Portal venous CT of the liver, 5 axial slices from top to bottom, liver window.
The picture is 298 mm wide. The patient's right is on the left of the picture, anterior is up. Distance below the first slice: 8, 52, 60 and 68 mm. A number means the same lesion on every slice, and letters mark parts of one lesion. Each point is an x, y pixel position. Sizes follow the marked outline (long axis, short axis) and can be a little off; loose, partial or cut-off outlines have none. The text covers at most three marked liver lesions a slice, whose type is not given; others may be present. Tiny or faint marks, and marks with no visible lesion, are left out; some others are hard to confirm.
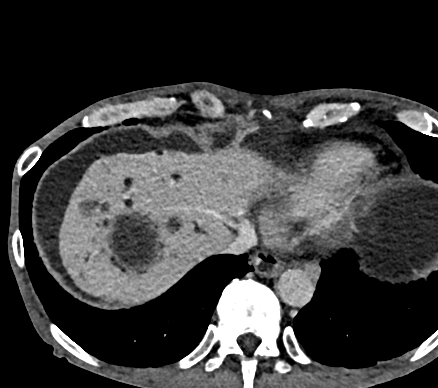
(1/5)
One marked liver lesion appears as three separate parts on this slice. (1a) 41 by 39 mm rounded hypoattenuating part in the right liver lobe, at (134, 243). (1b) Hypoattenuating, poorly enhancing part in the right hepatic lobe, at (88, 207). (1c) 10 by 10 mm hypoattenuating part in the liver, at (173, 224). Part 1a measures about 30 HU against about 95 HU in the liver around it.
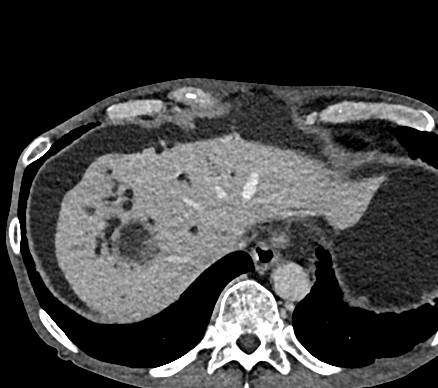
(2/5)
One marked liver lesion appears as two separate parts on this slice. (1a) 33 by 31 mm round poorly enhancing, hypoattenuating part in the right lobe, at (134, 243). (1b) Hypoattenuating part, 7 mm, in the right lobe, at (90, 210). Part 1a is hypoattenuating to the liver parenchyma by about 55 HU (40 versus 95 HU).
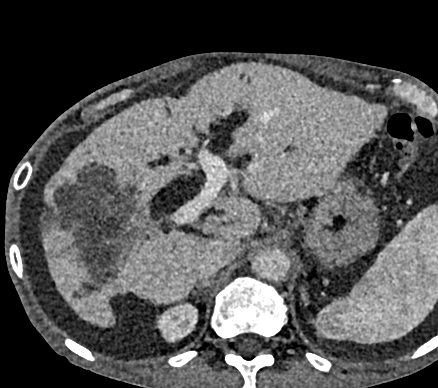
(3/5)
(2) Large lobulated poorly enhancing, hypoattenuating mass in the right hepatic lobe. It is hypoattenuating to the liver parenchyma by about 45 HU (50 versus 95 HU). Its outline is notched, as when neighboring lesions touch. It lies at (104, 221).
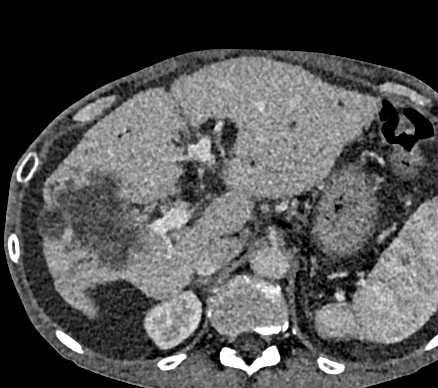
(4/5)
(2) A hypoattenuating lesion is seen in the right liver lobe; it measures about 78 by 62 mm on this slice. Its attenuation is about 50 HU; the adjacent liver is about 95 HU. It is partially enhancing, ranging from about 25 to 85 HU.
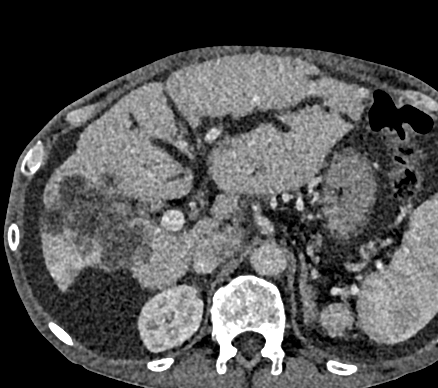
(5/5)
(2) Hypoattenuating mass in the right lobe, about 81 by 58 mm. It is hypoattenuating to the liver parenchyma by about 45 HU (50 versus 95 HU). It is partially enhancing, ranging from about 25 to 80 HU.
Summary: Marked liver lesions in the right lobe; areas that are separate on one slice join above or below it.